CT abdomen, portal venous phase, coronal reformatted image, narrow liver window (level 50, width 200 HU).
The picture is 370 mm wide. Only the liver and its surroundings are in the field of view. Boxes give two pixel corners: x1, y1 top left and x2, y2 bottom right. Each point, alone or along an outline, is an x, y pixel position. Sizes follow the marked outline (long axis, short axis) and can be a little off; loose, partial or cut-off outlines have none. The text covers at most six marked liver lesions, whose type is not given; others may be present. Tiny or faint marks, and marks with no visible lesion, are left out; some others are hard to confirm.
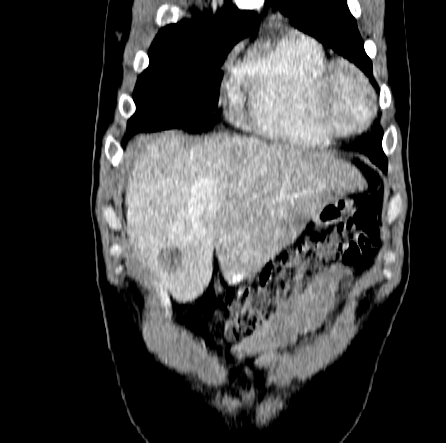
FINDINGS: At least two marked liver lesions are seen on this plane. (1) Faintly hyperattenuating lesion, in the left lobe, at (209, 198). (2) 20 x 17 mm round poorly enhancing, hypoattenuating lesion in the liver, outline 165,248 178,248 178,250 180,251 181,262 177,267 177,269 169,269 169,267 161,259 160,253 161,251 164,251. Lesion 1's attenuation is about 115 HU; the adjacent liver is about 105 HU.
Summary: Multiple liver lesions.